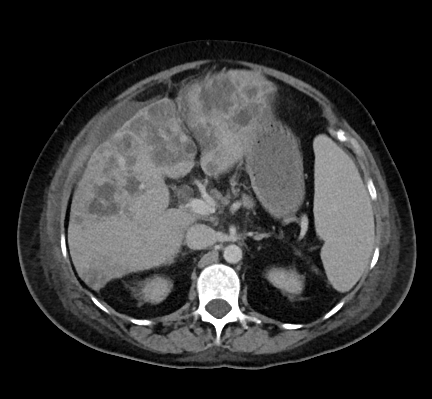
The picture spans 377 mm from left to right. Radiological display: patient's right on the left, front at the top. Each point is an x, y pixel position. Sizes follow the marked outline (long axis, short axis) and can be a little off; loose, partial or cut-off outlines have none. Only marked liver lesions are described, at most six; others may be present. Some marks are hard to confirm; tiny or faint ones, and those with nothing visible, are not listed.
CT of the upper abdomen with intravenous contrast, portal venous phase, transverse slice, soft-tissue window, W 360 L 60.
{"findings": "There are four marked areas on this slice; they are parts of two liver lesions. (1a) Large hypoattenuating part, in the liver, at (157, 129). (1b) Large lobulated poorly enhancing, hypoattenuating part in the left liver lobe, at (241, 104). (1c) 33 by 20 mm ovoid hypoattenuating part in the right liver lobe, toward the back, at (95, 276). (2) Rounded hypoattenuating, poorly enhancing focal lesion, 12 by 11 mm, in the left liver lobe, at (211, 167).", "appearance": "Part 1a is hypoattenuating to the liver parenchyma by about 30 HU (50 versus 80 HU). It enhances only in part, measuring from about 20 to 80 HU. Its outline is notched, as when neighboring lesions touch.", "impression": "Multiple liver lesions in both lobes. All are hypoattenuating to the liver."}